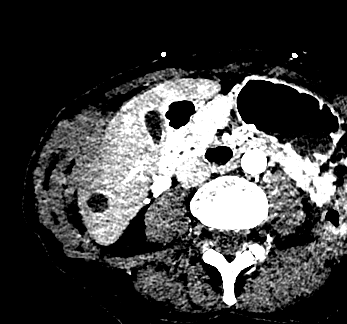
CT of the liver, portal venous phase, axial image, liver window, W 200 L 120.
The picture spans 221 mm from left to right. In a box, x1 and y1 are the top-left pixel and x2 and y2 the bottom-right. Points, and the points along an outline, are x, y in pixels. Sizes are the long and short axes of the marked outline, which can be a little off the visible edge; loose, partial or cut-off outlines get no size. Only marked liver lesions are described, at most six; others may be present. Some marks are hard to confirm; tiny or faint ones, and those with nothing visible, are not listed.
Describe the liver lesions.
A rounded hypoattenuating focal lesion is seen in the right liver lobe. It is larger on the slices below.
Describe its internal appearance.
Its attenuation is about 30 HU; the adjacent liver is about 160 HU. It is well defined.
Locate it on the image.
Location on the image: (98, 203).